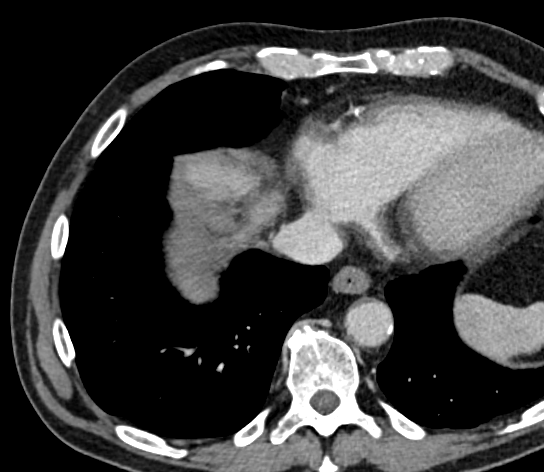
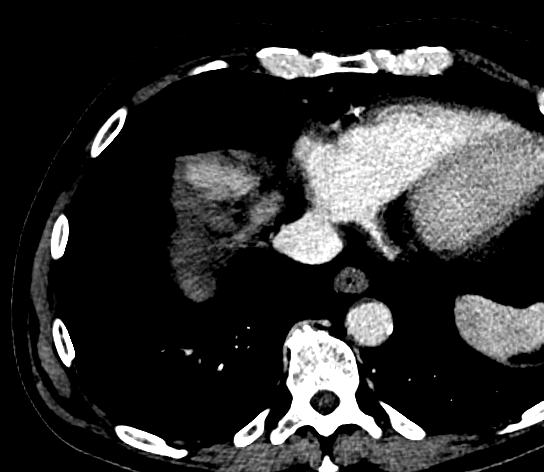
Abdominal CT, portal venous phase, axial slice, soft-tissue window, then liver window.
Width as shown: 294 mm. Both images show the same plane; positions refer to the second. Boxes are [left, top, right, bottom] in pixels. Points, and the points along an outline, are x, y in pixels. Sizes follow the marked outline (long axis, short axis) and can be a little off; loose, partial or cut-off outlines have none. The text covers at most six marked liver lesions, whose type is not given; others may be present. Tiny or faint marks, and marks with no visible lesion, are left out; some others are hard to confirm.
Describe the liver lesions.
There is a lobulated mass mostly in the right hepatic lobe. This slice passes near its upper end.
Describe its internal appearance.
Its outline is notched, as when neighboring lesions touch.
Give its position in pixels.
It lies at (210, 230).